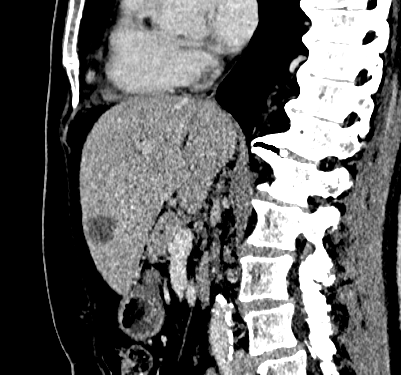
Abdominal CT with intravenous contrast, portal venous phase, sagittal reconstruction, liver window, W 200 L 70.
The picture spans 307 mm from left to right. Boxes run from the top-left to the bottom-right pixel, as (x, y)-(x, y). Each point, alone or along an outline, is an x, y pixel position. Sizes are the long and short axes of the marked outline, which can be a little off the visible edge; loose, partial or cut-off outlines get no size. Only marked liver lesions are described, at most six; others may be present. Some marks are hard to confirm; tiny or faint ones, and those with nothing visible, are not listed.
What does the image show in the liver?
A round poorly enhancing, hypoattenuating lesion is seen in the left liver lobe; it measures about 2.4 x 2.4 cm on this plane.
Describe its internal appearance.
Its attenuation is about 45 HU; the adjacent liver is about 90 HU.
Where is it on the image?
Location on the image: (87, 216)-(115, 243).